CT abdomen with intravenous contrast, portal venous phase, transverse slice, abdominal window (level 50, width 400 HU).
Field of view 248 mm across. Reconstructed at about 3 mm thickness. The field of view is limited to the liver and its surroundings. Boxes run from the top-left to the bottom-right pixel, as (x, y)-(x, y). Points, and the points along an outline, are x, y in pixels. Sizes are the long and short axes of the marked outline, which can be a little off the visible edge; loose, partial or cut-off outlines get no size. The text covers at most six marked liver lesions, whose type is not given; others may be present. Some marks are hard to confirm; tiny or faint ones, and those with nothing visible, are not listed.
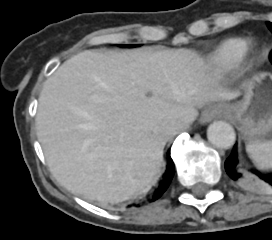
Description: Hypoattenuating lesion in the liver, about 6 mm. It is too small to characterize. Position: (146, 91)-(151, 97).
IMPRESSION: Hypoattenuating lesion in the liver, up to 6 mm here.